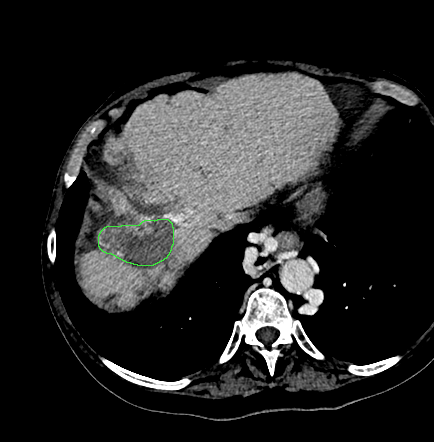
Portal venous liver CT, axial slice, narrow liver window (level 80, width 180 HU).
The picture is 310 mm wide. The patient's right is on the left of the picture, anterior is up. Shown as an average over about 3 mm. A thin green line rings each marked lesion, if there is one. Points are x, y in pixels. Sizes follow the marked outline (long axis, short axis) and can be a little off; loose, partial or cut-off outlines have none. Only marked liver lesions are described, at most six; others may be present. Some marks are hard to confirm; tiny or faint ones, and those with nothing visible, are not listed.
An oval hypoattenuating, poorly enhancing mass is seen in the right liver lobe; it measures about 54 x 31 mm on this slice. It is hypoattenuating to the liver parenchyma by about 30 HU (55 versus 85 HU).